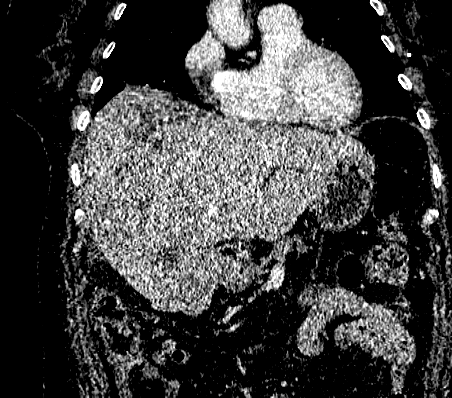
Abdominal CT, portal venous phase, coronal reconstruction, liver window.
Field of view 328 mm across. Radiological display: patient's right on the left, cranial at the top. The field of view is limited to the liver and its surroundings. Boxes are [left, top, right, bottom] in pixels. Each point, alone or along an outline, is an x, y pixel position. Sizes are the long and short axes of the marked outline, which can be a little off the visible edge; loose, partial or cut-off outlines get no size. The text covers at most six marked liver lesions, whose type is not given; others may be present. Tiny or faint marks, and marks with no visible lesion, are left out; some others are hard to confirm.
- Findings: At least four marked liver lesions are seen on this plane. (1) Heterogeneously enhancing mass, in the liver, at (155, 125). (2) Large lobulated lesion with heterogeneous contrast enhancement in the right liver lobe, at (114, 207). (3) Hypoattenuating lesion in the liver, at (196, 297). (4) Rounded hypoattenuating, poorly enhancing focal lesion, 2.1 x 1.9 cm, in the liver, outline 161,245 175,246 176,248 181,250 181,261 177,269 165,272 156,261 156,253 159,246.
- Appearance: Lesion 1 is partially enhancing, ranging from about 10 to 115 HU.
- Impression: Multiple liver lesions.